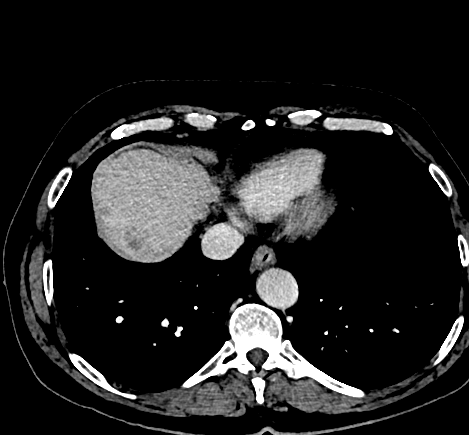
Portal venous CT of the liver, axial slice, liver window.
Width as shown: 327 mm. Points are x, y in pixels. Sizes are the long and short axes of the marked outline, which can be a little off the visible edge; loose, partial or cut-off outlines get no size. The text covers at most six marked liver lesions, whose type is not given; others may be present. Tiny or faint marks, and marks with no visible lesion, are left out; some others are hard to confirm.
- Findings: There is a hypoattenuating lesion in the right lobe.
- Appearance: It measures about 60 HU against about 95 HU in the liver around it.
- Position: (134, 243).
- Impression: Hypoattenuating lesion in the right lobe.